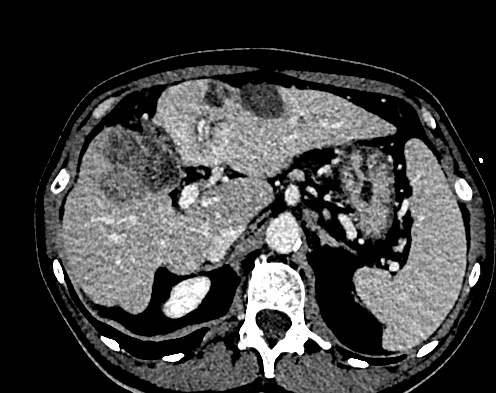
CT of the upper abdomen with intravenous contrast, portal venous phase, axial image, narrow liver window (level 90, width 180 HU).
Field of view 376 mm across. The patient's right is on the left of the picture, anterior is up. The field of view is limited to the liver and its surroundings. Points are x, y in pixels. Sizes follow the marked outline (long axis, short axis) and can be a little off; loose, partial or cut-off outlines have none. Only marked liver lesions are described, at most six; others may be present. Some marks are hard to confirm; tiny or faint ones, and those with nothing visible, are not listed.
{"findings": "This slice shows two marked areas that join into one lesion outside it. (1a) Hypoattenuating part, 68 by 57 mm, mostly in the right hepatic lobe, at (137, 164). (1b) Hypoattenuating part, 60 by 26 mm overall, in the left lobe, abutting the liver capsule, at (263, 100).", "appearance": "Part 1a measures about 65 HU against about 105 HU in the liver around it. It enhances only in part, measuring from about 30 to 95 HU."}